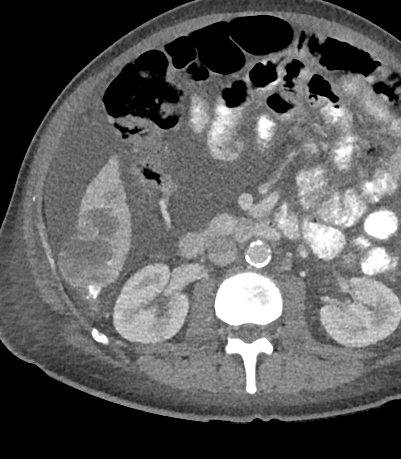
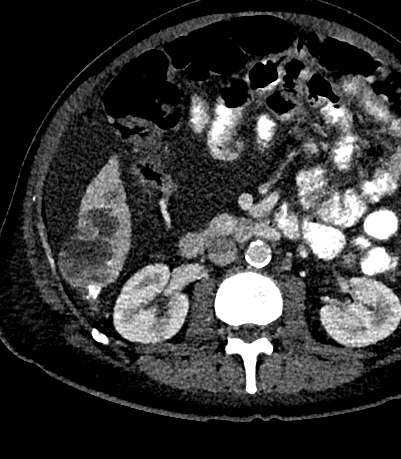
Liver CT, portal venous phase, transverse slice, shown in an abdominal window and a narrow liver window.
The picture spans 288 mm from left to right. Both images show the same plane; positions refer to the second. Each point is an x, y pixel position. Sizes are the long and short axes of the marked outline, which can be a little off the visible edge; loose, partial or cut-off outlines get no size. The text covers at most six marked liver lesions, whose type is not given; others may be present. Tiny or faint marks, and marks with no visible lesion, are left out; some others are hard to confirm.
- Findings: One marked liver lesion appears as two separate parts on this slice. (1a) Large hypoattenuating part in the right liver lobe, at (84, 250). (1b) Hypoattenuating part, 9 mm, in the right hepatic lobe, at (111, 196).
- Appearance: Part 1a measures about 50 HU against about 100 HU in the liver around it. It is partially enhancing, ranging from about 20 to 90 HU.